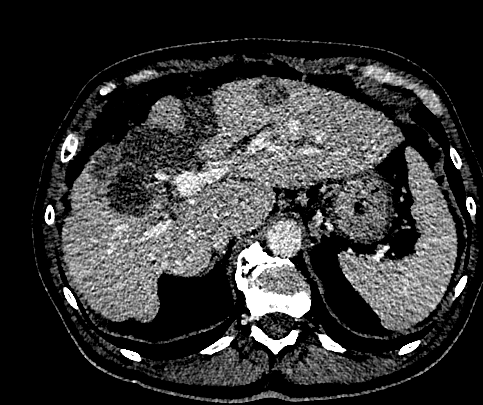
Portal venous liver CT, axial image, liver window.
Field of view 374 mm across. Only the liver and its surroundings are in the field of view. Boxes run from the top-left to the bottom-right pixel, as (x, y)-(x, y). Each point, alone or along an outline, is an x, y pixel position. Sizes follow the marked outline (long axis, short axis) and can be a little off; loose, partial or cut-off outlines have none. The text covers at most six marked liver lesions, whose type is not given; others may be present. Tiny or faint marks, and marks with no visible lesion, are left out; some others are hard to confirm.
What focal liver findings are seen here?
This slice shows two marked liver lesions. (1) Lobulated poorly enhancing, hypoattenuating lesion mostly in the right hepatic lobe, abutting the liver capsule, 112 x 59 mm overall, outline (192, 97) (207, 100) (213, 124) (211, 133) (195, 143) (194, 159) (176, 170) (154, 175) (159, 193) (143, 214) (114, 210) (105, 195) (105, 185) (88, 172) (91, 157) (106, 145) (120, 145) (133, 130) (144, 126) (177, 132) (184, 123) (183, 103). (2) Hypoattenuating focal lesion, 26 x 23 mm, in the left hepatic lobe, abutting the liver capsule, within (256, 77)-(288, 106).
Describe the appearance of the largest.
Lesion 1 is hypoattenuating to the liver parenchyma by about 50 HU (40 versus 90 HU). It could be a cluster of lesions or two adjacent lesions that have merged.